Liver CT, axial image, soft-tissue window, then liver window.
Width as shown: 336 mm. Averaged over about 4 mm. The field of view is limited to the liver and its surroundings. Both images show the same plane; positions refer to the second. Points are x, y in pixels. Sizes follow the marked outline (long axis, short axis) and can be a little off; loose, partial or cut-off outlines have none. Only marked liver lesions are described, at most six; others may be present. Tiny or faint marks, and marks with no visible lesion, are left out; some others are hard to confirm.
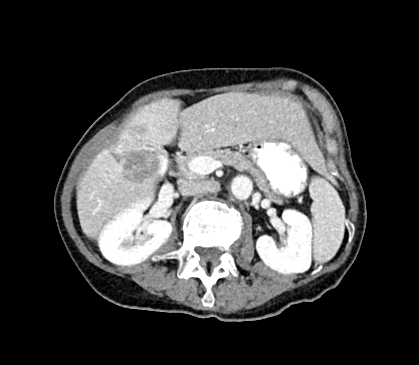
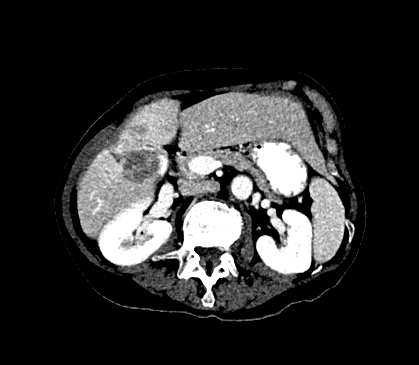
Findings: One marked liver lesion appears as two separate parts on this slice. (1a) Rounded hypoattenuating part mostly in the right hepatic lobe, at (140, 165). This slice passes near its lower end. (1b) Hypoattenuating part in the liver, at (139, 130). It is larger on the slices above. Part 1a's attenuation is about 95 HU; the adjacent liver is about 145 HU.